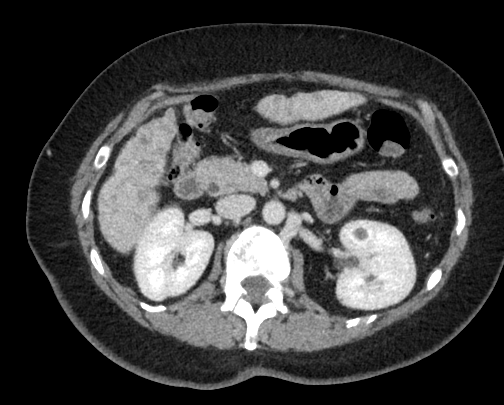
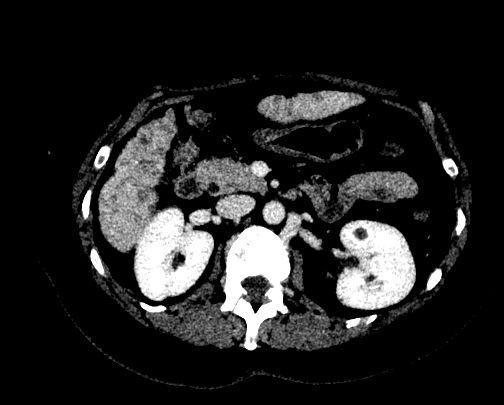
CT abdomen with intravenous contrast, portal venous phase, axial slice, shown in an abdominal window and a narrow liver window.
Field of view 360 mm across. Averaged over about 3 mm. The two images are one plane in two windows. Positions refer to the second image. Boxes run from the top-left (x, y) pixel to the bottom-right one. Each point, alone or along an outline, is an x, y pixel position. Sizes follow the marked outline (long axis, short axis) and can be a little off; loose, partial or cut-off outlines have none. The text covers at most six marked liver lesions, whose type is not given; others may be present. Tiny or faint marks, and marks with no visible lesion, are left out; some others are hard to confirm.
{"findings": "A hypoattenuating lesion is seen in the right liver lobe; it measures about 8 mm on this slice. At this size it is too small to characterize.", "position": "Its edge follows 140,191 146,192 147,198 145,200 142,201 138,198 138,193.", "impression": "Hypoattenuating lesion, 8 mm, in the right liver lobe."}